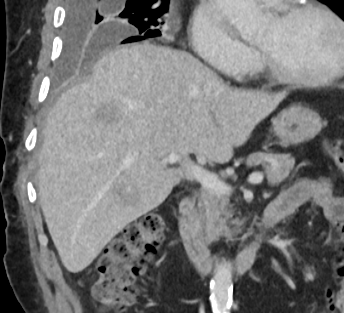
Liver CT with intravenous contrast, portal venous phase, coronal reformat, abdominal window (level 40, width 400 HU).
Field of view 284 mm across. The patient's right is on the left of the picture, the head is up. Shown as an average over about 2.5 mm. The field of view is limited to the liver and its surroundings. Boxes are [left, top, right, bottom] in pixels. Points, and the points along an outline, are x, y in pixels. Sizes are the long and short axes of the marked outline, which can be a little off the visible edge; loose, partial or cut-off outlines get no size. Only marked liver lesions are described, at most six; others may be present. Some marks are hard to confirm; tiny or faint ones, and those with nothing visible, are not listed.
Two marked liver lesions are seen on this plane. (1) 27 x 20 mm oval hypoattenuating focal lesion in the right hepatic lobe, outline 116,182 125,182 130,184 131,186 136,187 140,193 139,204 136,206 121,206 118,204 110,192 111,187. (2) Hypoattenuating lesion in the right hepatic lobe, at (108, 113). Only its margin lies in this plane. Lesion 1 is hypoattenuating to the liver parenchyma by about 25 HU (80 versus 105 HU).